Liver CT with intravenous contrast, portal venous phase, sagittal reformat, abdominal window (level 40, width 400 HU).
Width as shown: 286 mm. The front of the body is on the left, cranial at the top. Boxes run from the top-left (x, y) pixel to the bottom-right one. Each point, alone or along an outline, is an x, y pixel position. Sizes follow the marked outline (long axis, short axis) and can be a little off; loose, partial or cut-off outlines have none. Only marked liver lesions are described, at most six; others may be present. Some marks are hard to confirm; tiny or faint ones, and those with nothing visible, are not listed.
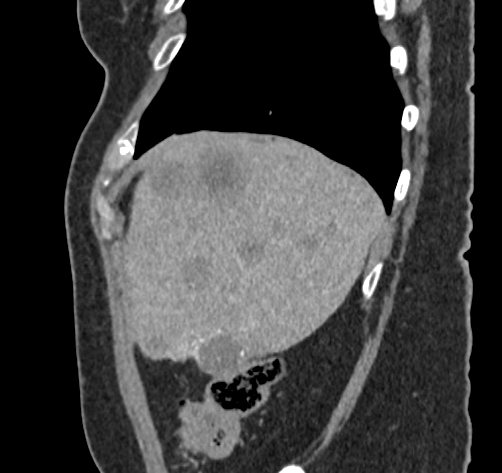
This plane shows at least four marked liver lesions. (1) Lobulated hypoattenuating mass, 58 by 34 mm overall, in the right liver lobe, within (149, 146) to (248, 206). (2) Hypoattenuating focal lesion, 24 by 21 mm, in the right hepatic lobe, within (182, 252) to (215, 290). (3) 18 by 16 mm round hypoattenuating focal lesion in the right lobe, within (237, 237) to (264, 266). (4) Round hypoattenuating, poorly enhancing lesion, 10 by 9 mm, in the right hepatic lobe, within (301, 235) to (318, 250). Lesion 1 measures about 50 HU against about 75 HU in the liver around it. Its outline is notched, as when neighboring lesions touch.